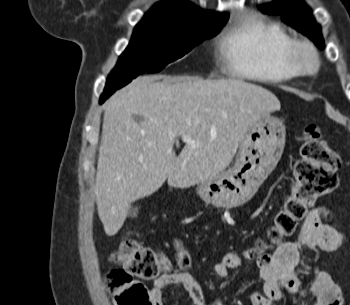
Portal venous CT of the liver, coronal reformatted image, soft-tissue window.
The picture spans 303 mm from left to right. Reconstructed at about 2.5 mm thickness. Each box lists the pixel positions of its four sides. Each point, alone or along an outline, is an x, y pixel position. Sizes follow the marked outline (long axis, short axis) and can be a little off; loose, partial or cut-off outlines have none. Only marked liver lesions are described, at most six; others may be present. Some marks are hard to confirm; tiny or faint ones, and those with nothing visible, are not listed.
FINDINGS: There is a hypoattenuating lesion in the liver, measuring about 11 x 9 mm. It is hypoattenuating to the liver parenchyma by about 70 HU (20 versus 90 HU). Its margin is well defined. Its outline runs through (132, 114) (141, 114) (144, 118) (141, 122) (137, 123) (133, 119).
IMPRESSION: Hypoattenuating lesion in the liver, 1.1 cm on this plane.